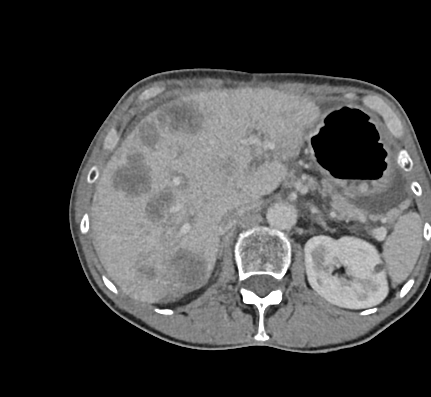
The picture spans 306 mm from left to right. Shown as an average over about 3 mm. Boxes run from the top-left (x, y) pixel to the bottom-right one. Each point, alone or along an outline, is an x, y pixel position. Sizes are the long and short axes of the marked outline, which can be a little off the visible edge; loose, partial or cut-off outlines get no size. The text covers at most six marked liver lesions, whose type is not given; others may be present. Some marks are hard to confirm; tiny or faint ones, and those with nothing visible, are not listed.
CT abdomen, portal venous phase, axial slice, soft-tissue window, W 350 L 50.
- Findings: There are five marked areas on this slice; they are parts of two liver lesions. (1a) Hypoattenuating, poorly enhancing part, 56 x 29 mm overall, in the right liver lobe, outline 134,149 141,151 144,155 145,162 150,169 152,190 159,191 169,189 174,195 174,203 171,208 170,217 165,221 156,222 148,218 145,210 145,197 127,196 120,190 116,189 112,184 113,172 125,162 128,153. (1b) Hypoattenuating, poorly enhancing part, 49 x 28 mm overall, in the liver, within (138, 100) to (203, 149). (2a) Poorly enhancing, hypoattenuating part, 34 x 31 mm, in the right lobe, toward the back, subcapsular, within (161, 249) to (208, 293). (2b) 17 x 12 mm ovoid hypoattenuating, poorly enhancing part in the right lobe, toward the back, within (136, 258) to (158, 279). (1c) Hypoattenuating part in the liver, at (226, 165).
- Appearance: Part 1a is hypoattenuating to the liver parenchyma by about 45 HU (45 versus 90 HU). Its outline is notched, as when neighboring lesions touch.
- Impression: Multiple liver lesions, up to 5.6 cm here. All are hypoattenuating to the liver.